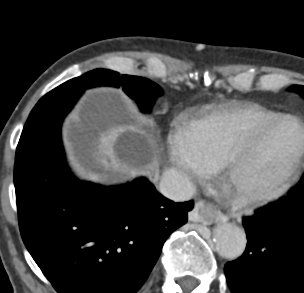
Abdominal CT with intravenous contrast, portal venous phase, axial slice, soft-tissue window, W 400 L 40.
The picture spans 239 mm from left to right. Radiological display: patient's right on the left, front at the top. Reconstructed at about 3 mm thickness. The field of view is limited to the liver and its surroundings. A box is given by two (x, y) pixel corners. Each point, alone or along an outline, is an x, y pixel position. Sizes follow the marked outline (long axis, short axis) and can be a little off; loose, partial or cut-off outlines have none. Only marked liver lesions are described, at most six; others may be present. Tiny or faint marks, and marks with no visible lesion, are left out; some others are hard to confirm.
Round hypoattenuating focal lesion in the liver, about 3.3 x 2.8 cm. Its attenuation is about 5 HU; the adjacent liver is about 70 HU. Its outline runs through (125, 131) (133, 131) (140, 133) (144, 135) (150, 142) (153, 149) (153, 156) (151, 161) (145, 167) (136, 168) (129, 166) (118, 159) (116, 156) (114, 151) (114, 144) (118, 136).